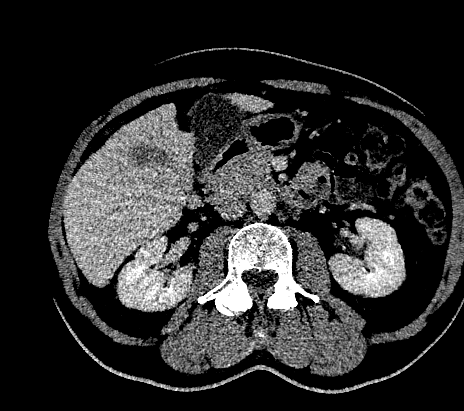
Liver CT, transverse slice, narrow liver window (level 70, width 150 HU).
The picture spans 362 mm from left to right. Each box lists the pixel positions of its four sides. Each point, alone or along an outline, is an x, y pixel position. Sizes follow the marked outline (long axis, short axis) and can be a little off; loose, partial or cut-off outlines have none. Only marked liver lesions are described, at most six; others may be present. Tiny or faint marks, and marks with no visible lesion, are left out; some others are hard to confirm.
- Findings: There is an oval hypoattenuating lesion mostly in the right hepatic lobe. This slice passes near its lower end.
- Appearance: Its attenuation is about 50 HU; the adjacent liver is about 80 HU.
- Position: (143, 154).
- Impression: Oval hypoattenuating lesion mostly in the right hepatic lobe on this slice.